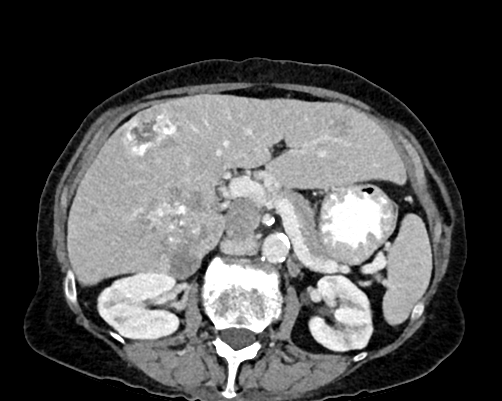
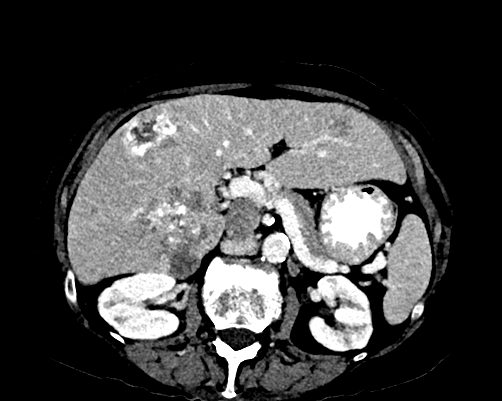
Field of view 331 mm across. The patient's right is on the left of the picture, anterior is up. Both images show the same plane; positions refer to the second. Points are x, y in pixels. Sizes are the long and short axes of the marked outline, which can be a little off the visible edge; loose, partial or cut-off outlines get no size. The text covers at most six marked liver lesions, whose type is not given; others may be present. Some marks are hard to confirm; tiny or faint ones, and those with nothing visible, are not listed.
Abdominal CT with intravenous contrast, portal venous phase, transverse slice, soft-tissue window, then liver window.
FINDINGS: This slice shows four marked areas, which belong to two liver lesions. (1a) Large part with heterogeneous enhancement in the liver, at (183, 231). (1b) Part with heterogeneous contrast enhancement, 3.3 x 2.6 cm, in the liver, at (148, 132). (2) Hypoattenuating focal lesion in the left liver lobe, at (341, 124). This slice passes near its lower end. (1c) Hypoattenuating part, in the right liver lobe, at (145, 222). Part 1a ranges from about 65 to 170 HU.
Impression: Multiple liver lesions in both lobes.